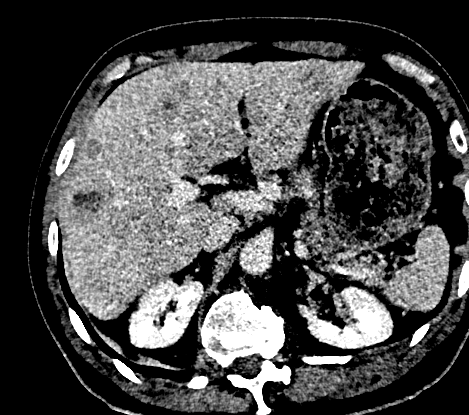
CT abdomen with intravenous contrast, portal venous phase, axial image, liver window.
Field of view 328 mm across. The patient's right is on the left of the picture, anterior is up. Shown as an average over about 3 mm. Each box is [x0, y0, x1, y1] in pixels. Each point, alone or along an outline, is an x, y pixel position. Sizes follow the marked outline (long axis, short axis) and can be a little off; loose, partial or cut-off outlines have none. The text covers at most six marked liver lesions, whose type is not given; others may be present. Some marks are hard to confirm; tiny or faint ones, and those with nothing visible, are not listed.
- Findings: This slice shows at least seven marked areas, which belong to at least five liver lesions. (1a) Large part, mainly in the right lobe, at (135, 226). (2a) Lobulated hypoattenuating part mainly in the left lobe, at (183, 90). (3) Slightly hypoattenuating focal lesion in the right liver lobe, at (94, 286). (1b) Hypoattenuating part in the liver, at (156, 190). (4) Hypoattenuating focal lesion, 12 by 12 mm, in the right lobe, within [84, 139, 100, 156]. (5) Hypoattenuating lesion, in the left lobe, at (303, 81).
- Impression: Multiple liver lesions in both lobes.